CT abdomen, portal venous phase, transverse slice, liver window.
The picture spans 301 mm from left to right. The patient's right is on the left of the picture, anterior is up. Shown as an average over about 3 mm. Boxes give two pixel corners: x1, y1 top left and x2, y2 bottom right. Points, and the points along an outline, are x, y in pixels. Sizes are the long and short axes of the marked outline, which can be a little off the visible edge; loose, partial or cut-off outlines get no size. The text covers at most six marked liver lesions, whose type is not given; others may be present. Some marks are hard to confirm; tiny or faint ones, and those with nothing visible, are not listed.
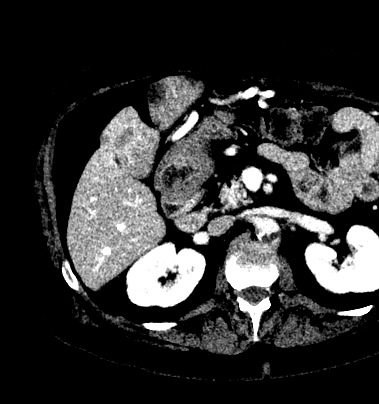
On this image: At least two marked liver lesions are seen on this slice. (1) 13 x 10 mm hypoattenuating lesion in the liver, within x1=150 y1=86 x2=162 y2=102. (2) Hypoattenuating lesion, in the right liver lobe, anteriorly, at (121, 140). This slice passes near its lower end. Lesion 1 measures about 10 HU against about 85 HU in the liver around it.
Summary: Multiple liver lesions.